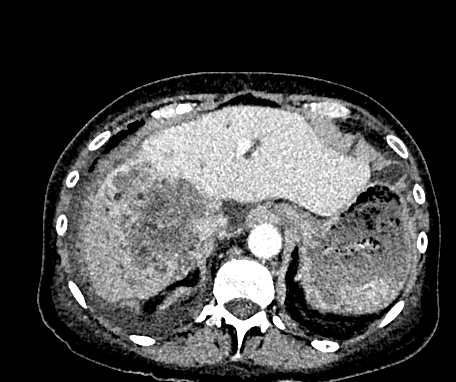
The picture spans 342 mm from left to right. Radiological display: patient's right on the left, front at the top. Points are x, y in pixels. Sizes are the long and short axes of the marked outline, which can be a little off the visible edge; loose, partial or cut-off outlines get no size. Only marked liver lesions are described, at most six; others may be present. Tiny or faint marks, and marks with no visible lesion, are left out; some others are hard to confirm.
Abdominal CT, axial slice, liver window, W 150 L 40.
A large hypoattenuating mass is seen mainly in the right lobe. It is hypoattenuating to the liver parenchyma by about 20 HU (45 versus 65 HU). Position: (159, 214).